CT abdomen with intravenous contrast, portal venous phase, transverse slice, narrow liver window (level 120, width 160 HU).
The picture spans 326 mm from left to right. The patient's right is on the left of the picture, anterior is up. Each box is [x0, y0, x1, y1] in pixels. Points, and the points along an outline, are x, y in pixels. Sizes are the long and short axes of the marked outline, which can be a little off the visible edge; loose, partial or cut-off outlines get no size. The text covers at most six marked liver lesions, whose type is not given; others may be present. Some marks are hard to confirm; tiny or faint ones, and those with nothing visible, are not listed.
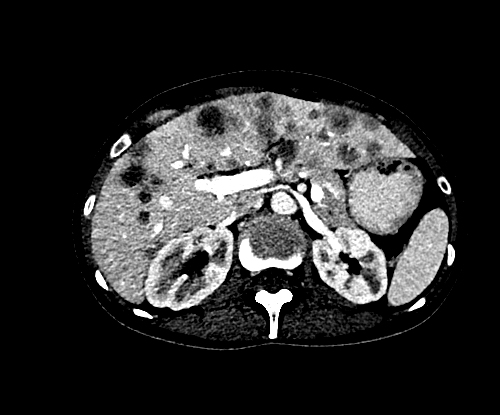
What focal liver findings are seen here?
There are seven marked areas on this slice; they are parts of six liver lesions. (1) Large hypoattenuating lesion, in the liver, at (272, 121). (2) Hypoattenuating lesion in the right hepatic lobe, at (134, 175). It is larger on the slices below. (3a) Lobulated hypoattenuating part in the left hepatic lobe, 45 by 15 mm overall, within [309, 110, 376, 133]. (3b) Hypoattenuating part in the liver, 30 by 15 mm overall, within [336, 139, 381, 165]. (4) Hypoattenuating lesion in the right lobe, at (156, 244). It is larger on the slices above. (5) Hypoattenuating focal lesion, 8 mm, in the right lobe, within [138, 211, 148, 222]. Lesion 5 is too small to characterize.
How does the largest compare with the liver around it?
Lesion 1's attenuation is about 100 HU; the adjacent liver is about 140 HU. It enhances unevenly, from about 50 to 145 HU. It may consist of adjoining lesions.